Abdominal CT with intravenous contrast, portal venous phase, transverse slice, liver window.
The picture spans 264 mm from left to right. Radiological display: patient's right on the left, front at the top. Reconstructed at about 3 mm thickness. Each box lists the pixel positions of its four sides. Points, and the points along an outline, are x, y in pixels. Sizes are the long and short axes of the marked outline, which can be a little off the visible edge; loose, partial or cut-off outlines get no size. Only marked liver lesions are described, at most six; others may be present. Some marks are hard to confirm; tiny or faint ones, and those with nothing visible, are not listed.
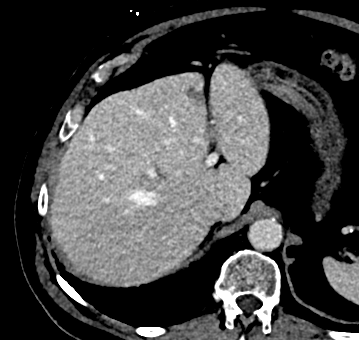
There is a hypoattenuating focal lesion in the left hepatic lobe. It lies at (190, 92).